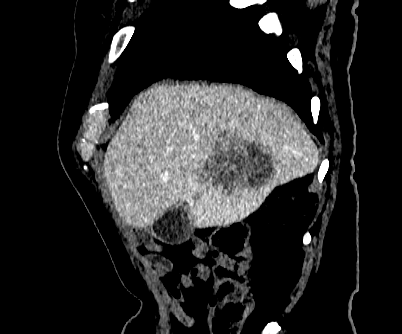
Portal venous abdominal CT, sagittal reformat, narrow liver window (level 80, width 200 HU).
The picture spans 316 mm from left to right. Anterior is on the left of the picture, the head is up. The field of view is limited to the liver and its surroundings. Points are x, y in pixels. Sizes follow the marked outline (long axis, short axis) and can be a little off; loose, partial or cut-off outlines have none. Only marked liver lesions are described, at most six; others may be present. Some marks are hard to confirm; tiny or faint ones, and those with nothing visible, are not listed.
Description: Hypoattenuating lesion in the right hepatic lobe, about 6.2 x 4.9 cm. It is hypoattenuating to the liver parenchyma by about 55 HU (55 versus 110 HU). It is partially enhancing, ranging from about 30 to 90 HU.
Conclusion: Hypoattenuating lesion in the right hepatic lobe, up to 6.2 cm here.